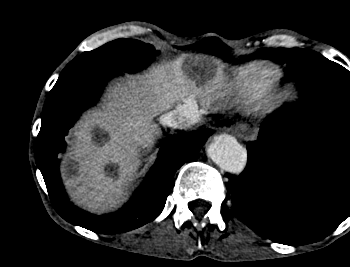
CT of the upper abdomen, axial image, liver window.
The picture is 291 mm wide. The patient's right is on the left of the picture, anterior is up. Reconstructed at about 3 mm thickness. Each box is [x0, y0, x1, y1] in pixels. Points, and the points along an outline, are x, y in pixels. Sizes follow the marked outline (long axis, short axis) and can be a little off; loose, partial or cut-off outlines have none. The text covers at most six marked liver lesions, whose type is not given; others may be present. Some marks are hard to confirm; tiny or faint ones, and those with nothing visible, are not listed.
Four marked liver lesions are seen on this slice. (1) 3.1 x 2.8 cm round hypoattenuating lesion in the left liver lobe, within [181, 54, 217, 87]. (2) Hypoattenuating focal lesion, 1.8 x 1.5 cm, in the right liver lobe, within [90, 125, 109, 145]. (3) Hypoattenuating lesion, 1.5 x 1.3 cm, in the right hepatic lobe, within [104, 163, 119, 178]. (4) Hypoattenuating focal lesion, in the right lobe, at (70, 169). This slice passes near its upper end. Lesion 1 measures about 60 HU against about 95 HU in the liver around it.